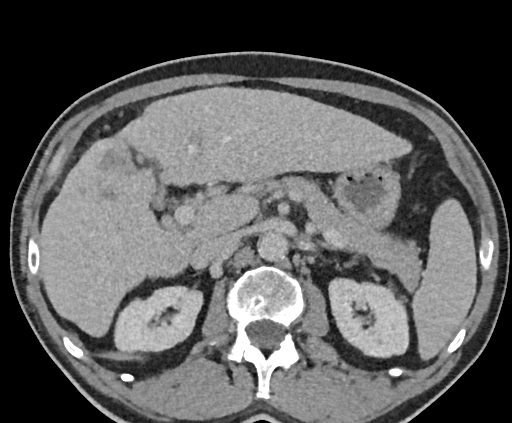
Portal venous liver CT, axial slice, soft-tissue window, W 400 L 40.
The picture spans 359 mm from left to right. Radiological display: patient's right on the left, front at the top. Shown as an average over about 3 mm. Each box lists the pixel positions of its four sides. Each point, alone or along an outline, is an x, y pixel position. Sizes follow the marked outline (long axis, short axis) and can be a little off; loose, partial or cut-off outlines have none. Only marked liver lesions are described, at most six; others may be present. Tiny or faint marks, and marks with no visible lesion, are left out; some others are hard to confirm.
Findings: One marked liver lesion appears as two separate parts on this slice. (1a) Poorly enhancing, hypoattenuating part, in the right hepatic lobe, at (113, 160). This slice passes near its lower end. (1b) Ovoid hypoattenuating, poorly enhancing part in the right hepatic lobe, at (108, 194). This slice passes near its lower end. Part 1a's attenuation is about 60 HU; the adjacent liver is about 95 HU.